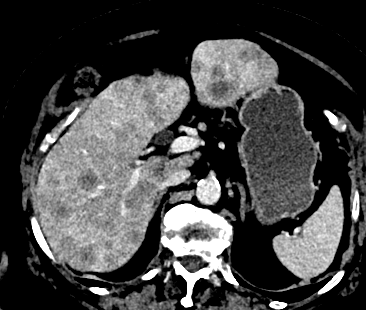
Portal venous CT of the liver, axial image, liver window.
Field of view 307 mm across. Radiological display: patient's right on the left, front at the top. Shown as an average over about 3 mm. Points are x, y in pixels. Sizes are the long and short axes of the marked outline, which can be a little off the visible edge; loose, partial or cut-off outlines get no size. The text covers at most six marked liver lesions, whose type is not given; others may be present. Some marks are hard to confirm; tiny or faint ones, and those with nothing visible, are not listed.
Findings: There are at least 12 marked areas on this slice; they are parts of at least six liver lesions. (1a) Large slightly hypoattenuating part mainly in the right lobe, at (142, 196). (1b) Slightly hypoattenuating part, in the liver, at (159, 113). (1c) 31 x 23 mm hypoattenuating part in the left hepatic lobe, at (219, 88). (1d) Ovoid hypoattenuating part, 34 x 23 mm, in the right hepatic lobe, toward the back, at (83, 257). (1e) Hypoattenuating part in the left hepatic lobe, subcapsular, at (251, 54). (1f) Hypoattenuating part, in the liver, at (127, 131). Part 1a is hypoattenuating to the liver parenchyma by about 15 HU (75 versus 90 HU). It may consist of adjoining lesions.
Summary: Multiple liver lesions in both lobes. All are hypoattenuating to the liver.